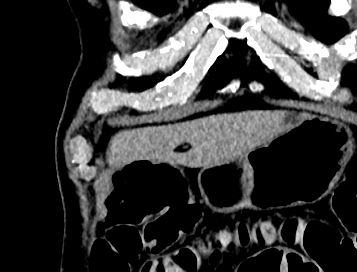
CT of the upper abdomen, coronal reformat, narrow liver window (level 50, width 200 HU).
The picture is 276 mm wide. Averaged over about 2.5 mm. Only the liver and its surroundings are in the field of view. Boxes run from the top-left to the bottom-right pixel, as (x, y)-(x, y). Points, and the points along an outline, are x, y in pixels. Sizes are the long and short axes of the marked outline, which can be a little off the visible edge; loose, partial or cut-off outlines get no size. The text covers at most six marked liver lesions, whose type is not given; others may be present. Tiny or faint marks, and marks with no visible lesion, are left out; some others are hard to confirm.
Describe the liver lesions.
There is an ovoid hypoattenuating focal lesion in the left hepatic lobe, subcapsular, measuring about 1.3 x 1.0 cm.
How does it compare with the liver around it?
It measures about 10 HU against about 50 HU in the liver around it.
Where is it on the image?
Its bounding box is (284, 112)-(300, 124).